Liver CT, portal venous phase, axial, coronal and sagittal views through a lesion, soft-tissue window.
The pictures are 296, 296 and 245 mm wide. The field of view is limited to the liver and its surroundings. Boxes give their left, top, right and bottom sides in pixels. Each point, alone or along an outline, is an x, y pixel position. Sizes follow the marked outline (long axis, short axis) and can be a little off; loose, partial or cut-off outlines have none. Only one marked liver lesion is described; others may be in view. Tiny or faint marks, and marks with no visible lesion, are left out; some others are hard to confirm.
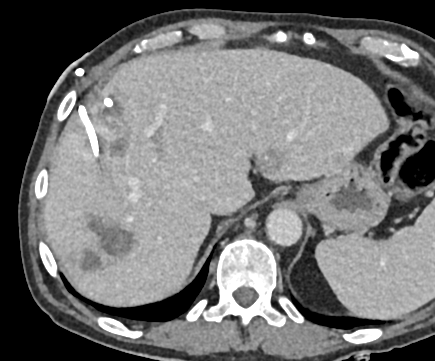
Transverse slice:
There is a hypoattenuating lesion in the liver, measuring about 2.0 x 1.6 cm. It is hypoattenuating to the liver parenchyma by about 30 HU (75 versus 105 HU). Position: left=258, top=148, right=284, bottom=174.
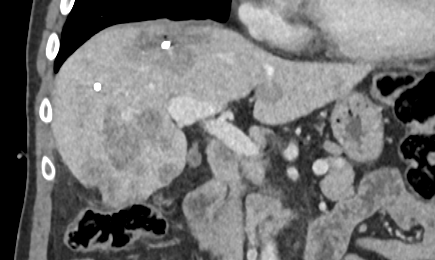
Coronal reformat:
1.8 x 1.7 cm. Location on the image: left=258, top=79, right=283, bottom=103.
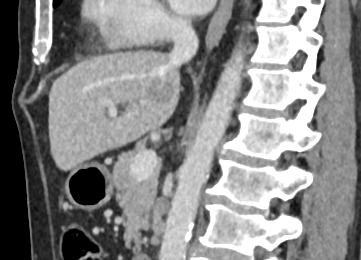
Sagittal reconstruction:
1.9 x 1.8 cm. Location on the image: left=148, top=79, right=174, bottom=103.
IMPRESSION: The lesion spans 18 mm transverse, 18 mm anteroposterior and 17 mm craniocaudal, volume about 2.9 mL.